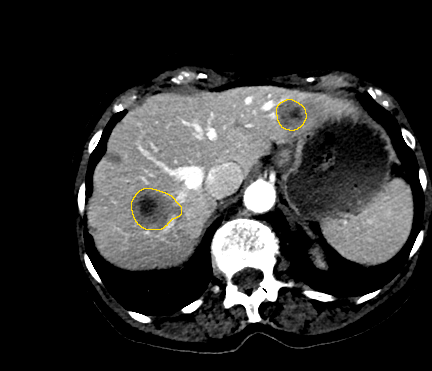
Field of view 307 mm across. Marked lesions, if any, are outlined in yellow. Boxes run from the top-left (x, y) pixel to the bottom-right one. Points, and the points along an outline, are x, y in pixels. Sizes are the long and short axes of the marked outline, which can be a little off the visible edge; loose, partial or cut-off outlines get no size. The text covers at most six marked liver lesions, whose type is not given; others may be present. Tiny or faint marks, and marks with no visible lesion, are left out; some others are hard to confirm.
Portal venous CT of the liver, axial image, narrow liver window (level 100, width 180 HU).
Two focal liver lesions are marked on this slice. (1) 3.5 x 2.8 cm hypoattenuating mass lesion in the right liver lobe, at (152, 209). (2) Round hypoattenuating focal lesion, 2.2 x 2.0 cm, mostly in the left hepatic lobe, at (291, 115). Lesion 1's attenuation is about 75 HU; the adjacent liver is about 115 HU. It enhances only in part, measuring from about 30 to 100 HU.